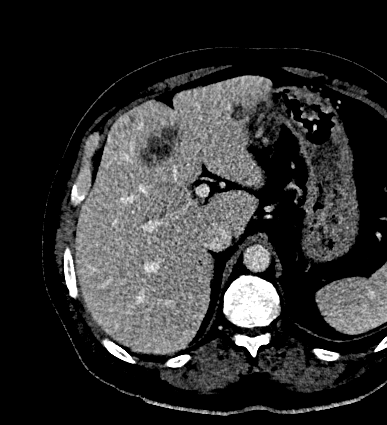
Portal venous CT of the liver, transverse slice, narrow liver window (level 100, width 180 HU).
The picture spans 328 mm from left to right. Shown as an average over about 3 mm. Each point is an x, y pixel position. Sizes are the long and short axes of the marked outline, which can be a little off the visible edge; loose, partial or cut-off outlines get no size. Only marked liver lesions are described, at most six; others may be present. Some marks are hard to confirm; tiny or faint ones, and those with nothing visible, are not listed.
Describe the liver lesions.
Two focal liver lesions are marked on this slice. (1) 42 by 24 mm poorly enhancing, hypoattenuating mass in the liver, at (159, 148). (2) Round poorly enhancing, hypoattenuating lesion, 16 by 14 mm, in the left lobe, at (239, 112).
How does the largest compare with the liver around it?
Lesion 1's attenuation is about 55 HU; the adjacent liver is about 105 HU.